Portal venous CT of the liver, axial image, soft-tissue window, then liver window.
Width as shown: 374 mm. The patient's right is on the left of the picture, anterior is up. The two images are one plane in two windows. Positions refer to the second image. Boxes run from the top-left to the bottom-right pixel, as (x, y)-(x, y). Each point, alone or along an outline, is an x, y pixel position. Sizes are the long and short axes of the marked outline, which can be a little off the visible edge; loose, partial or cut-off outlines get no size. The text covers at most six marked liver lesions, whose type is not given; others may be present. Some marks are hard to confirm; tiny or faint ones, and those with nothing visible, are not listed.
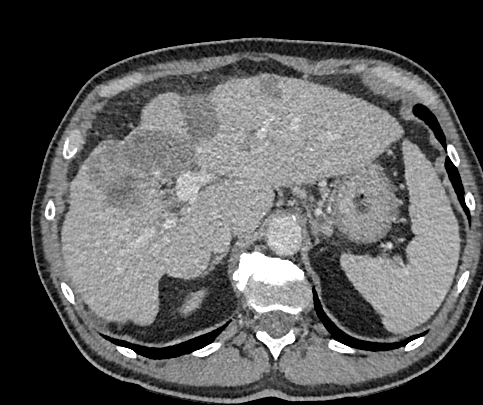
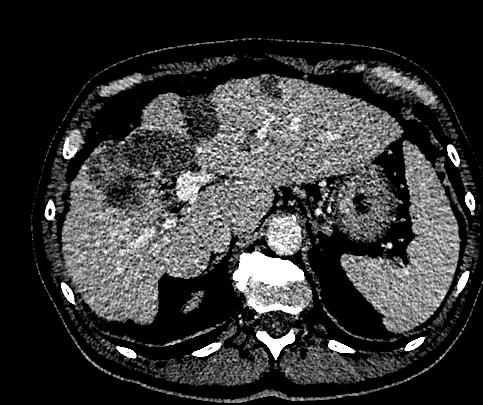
Two marked liver lesions are seen on this slice. (1) Hypoattenuating, poorly enhancing mass lesion mostly in the right hepatic lobe, subcapsular, 114 x 54 mm overall, outline (191, 94) (203, 94) (214, 105) (211, 134) (188, 143) (191, 158) (184, 165) (167, 171) (154, 169) (152, 185) (138, 205) (129, 209) (110, 206) (103, 190) (86, 171) (92, 152) (105, 141) (123, 143) (141, 130) (186, 139) (181, 108). (2) 21 x 18 mm round poorly enhancing, hypoattenuating lesion in the left liver lobe, outline (266, 76) (272, 76) (278, 80) (278, 85) (281, 91) (279, 99) (273, 101) (268, 100) (263, 98) (260, 94) (260, 80). Lesion 1's attenuation is about 50 HU; the adjacent liver is about 90 HU. It may consist of adjoining lesions.